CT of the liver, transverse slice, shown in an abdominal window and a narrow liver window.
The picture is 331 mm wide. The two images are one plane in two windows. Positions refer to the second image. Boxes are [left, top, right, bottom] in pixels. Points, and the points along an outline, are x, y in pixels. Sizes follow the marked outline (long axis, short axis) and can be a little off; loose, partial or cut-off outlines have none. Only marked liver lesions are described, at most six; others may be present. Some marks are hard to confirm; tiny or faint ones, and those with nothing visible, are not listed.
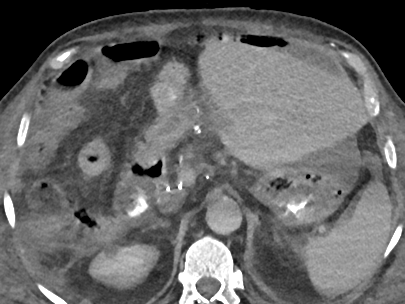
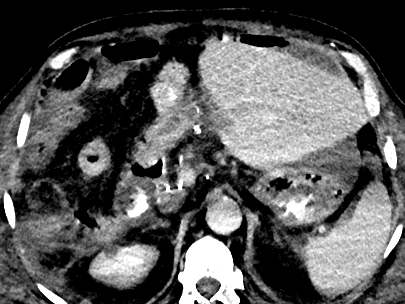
Findings: There is a focal lesion in the liver. Location on the image: (223, 125).
Impression: Focal lesion in the liver on this slice.